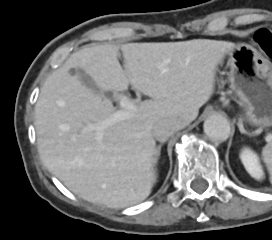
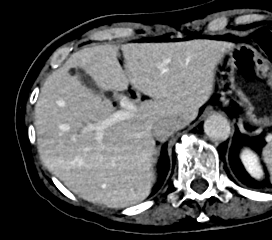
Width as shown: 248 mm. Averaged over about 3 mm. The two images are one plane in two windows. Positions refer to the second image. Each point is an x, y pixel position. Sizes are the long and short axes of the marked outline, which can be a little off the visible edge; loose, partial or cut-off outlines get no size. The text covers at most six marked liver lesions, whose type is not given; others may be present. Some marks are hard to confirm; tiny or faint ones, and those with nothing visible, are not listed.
CT abdomen, portal venous phase, transverse slice, soft-tissue window, then liver window.
{"findings": "There is a hypoattenuating lesion in the right hepatic lobe, toward the front, measuring about 0.6 cm. At this size it is too small to characterize.", "position": "(71, 71).", "impression": "Hypoattenuating lesion in the right hepatic lobe, 6 mm on this slice."}